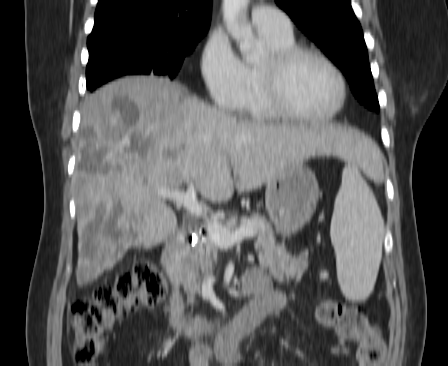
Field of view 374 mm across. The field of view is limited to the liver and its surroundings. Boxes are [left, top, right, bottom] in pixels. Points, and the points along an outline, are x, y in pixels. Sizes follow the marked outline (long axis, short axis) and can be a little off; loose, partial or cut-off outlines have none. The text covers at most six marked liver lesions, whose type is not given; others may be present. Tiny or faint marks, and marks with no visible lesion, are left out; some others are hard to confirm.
CT of the liver with intravenous contrast, portal venous phase, coronal reconstruction, soft-tissue window, W 400 L 40.
FINDINGS: This plane shows four marked liver lesions. (1) Large hypoattenuating mass in the right liver lobe, at (95, 158). (2) Large hypoattenuating lesion in the right lobe, subcapsular, at (111, 228). (3) Poorly enhancing, hypoattenuating lesion in the liver, at (172, 153). Only its margin lies in this plane. (4) Hypoattenuating lesion in the liver, at (145, 180). This plane passes near its edge. Lesion 1 measures about 35 HU against about 65 HU in the liver around it. It enhances only in part, measuring from about 5 to 70 HU. It may consist of adjoining lesions.
IMPRESSION: Four liver lesions on this plane. All are hypoattenuating to the liver.